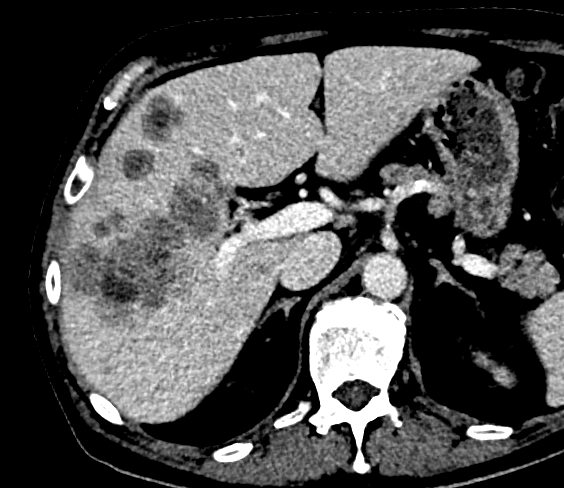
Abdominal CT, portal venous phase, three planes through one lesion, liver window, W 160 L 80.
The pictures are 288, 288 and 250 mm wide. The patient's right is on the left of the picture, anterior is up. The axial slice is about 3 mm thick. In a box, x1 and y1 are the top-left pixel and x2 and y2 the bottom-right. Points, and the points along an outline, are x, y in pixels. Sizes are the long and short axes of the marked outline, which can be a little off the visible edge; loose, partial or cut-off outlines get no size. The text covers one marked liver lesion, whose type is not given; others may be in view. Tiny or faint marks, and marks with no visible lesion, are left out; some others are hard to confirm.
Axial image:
A round hypoattenuating, poorly enhancing lesion is seen in the right hepatic lobe, anteriorly; it measures about 2.4 x 2.0 cm on this slice. It is hypoattenuating to the liver parenchyma by about 50 HU (55 versus 105 HU). Outline: 156,96 167,98 182,113 180,123 163,140 150,139 144,134 142,128 142,116 150,100.
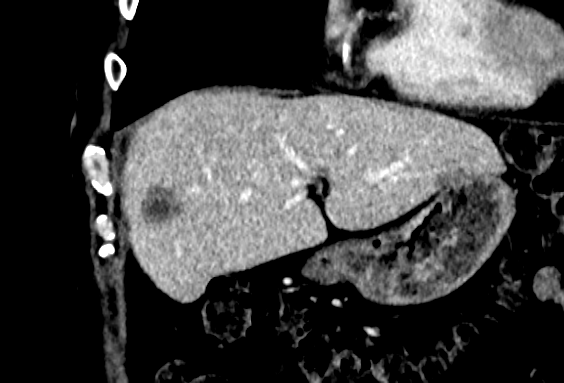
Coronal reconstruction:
2.2 x 2.1 cm. Its edge follows 152,186 163,186 172,190 182,205 181,212 161,226 148,224 142,212 142,201.
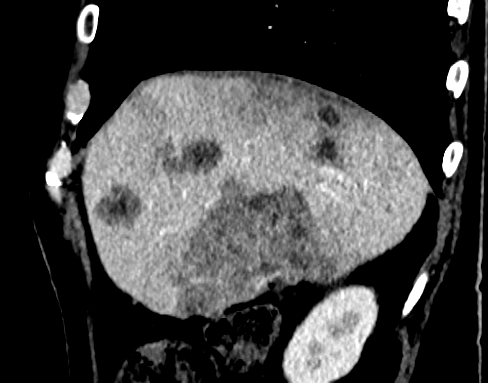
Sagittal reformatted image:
2.4 x 2.1 cm. Outline: 113,186 126,186 135,193 140,201 140,212 130,226 109,226 99,218 96,212 100,199.
Impression: The lesion has a longest axial diameter of 24 mm over all slices, spans 21 mm from top to bottom and holds about 4.5 mL.